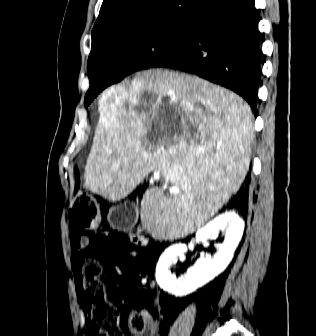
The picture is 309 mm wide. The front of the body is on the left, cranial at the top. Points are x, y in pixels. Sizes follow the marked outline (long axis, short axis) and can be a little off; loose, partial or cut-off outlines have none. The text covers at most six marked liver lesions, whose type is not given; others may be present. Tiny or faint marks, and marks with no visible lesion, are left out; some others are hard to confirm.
CT of the upper abdomen, sagittal reformat, narrow liver window (level 50, width 160 HU).
One marked liver lesion appears as at least two separate parts on this plane. (1a) Lobulated hypoattenuating part mostly in the right hepatic lobe, 74 by 56 mm overall, at (168, 125). (1b) Hyperattenuating part in the liver, at (105, 107). Part 1a measures about 45 HU against about 85 HU in the liver around it. Its outline is notched, as when neighboring lesions touch.